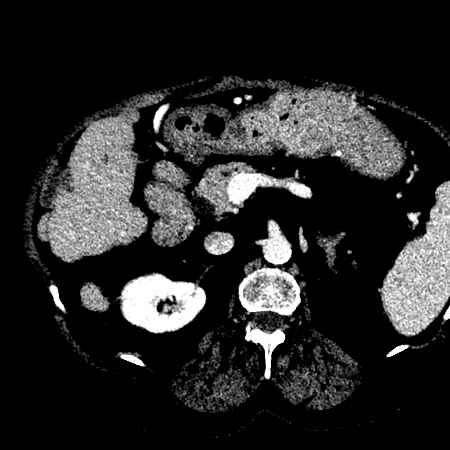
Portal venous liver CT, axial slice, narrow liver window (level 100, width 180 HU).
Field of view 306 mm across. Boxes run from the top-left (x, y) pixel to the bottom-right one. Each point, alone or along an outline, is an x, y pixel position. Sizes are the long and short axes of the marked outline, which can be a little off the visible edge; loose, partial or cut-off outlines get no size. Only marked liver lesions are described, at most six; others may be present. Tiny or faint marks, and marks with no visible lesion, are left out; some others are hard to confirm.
- Findings: A hypoattenuating focal lesion is seen in the right liver lobe, anteriorly; it measures about 3 mm on this slice. At this size it is too small to characterize.
- Position: Its bounding box is (104, 157) to (107, 160).
- Impression: Hypoattenuating focal lesion, 3 mm, in the right liver lobe.